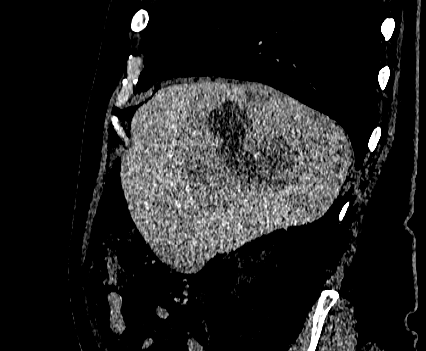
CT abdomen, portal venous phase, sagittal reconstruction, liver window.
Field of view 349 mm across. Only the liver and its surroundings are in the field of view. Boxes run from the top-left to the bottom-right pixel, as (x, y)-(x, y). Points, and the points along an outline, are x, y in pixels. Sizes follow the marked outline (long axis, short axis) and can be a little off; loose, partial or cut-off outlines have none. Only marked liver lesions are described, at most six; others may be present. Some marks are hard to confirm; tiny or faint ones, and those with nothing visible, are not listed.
- Findings: This plane shows a large lobulated hypoattenuating lesion in the right liver lobe.
- Appearance: Its attenuation is about 65 HU; the adjacent liver is about 85 HU. It enhances only in part, measuring from about 20 to 95 HU. It could be a cluster of lesions or two adjacent lesions that have merged.
- Position: (240, 142).
- Impression: Large lobulated hypoattenuating lesion in the right liver lobe.